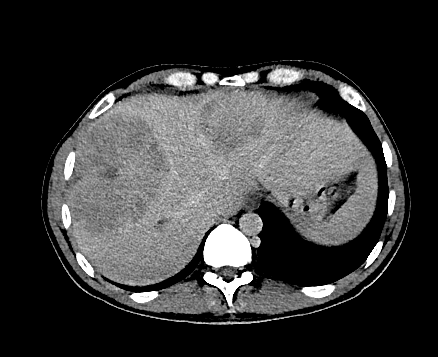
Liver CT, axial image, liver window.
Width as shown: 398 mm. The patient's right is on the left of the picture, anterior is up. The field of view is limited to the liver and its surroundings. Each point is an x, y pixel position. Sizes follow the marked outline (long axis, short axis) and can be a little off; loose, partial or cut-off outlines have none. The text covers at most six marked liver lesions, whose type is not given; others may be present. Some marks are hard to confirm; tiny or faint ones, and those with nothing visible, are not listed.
Three focal liver lesions are marked on this slice. (1) 11.4 x 8.4 cm oval slightly hypoattenuating lesion mostly in the right hepatic lobe, at (120, 168). (2) Mildly hypoattenuating lesion, 5.7 x 5.6 cm, in the left lobe, at (228, 126). (3) Hypoattenuating focal lesion, 1.2 x 0.8 cm, in the right hepatic lobe, at (161, 224). Lesion 1 measures about 60 HU against about 75 HU in the liver around it.